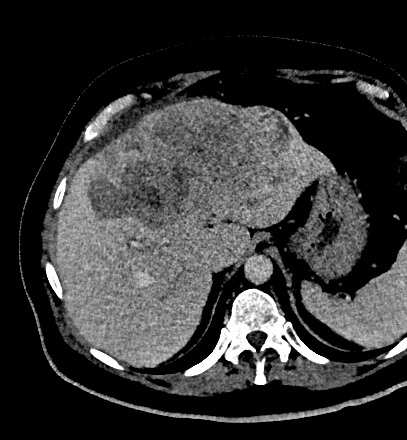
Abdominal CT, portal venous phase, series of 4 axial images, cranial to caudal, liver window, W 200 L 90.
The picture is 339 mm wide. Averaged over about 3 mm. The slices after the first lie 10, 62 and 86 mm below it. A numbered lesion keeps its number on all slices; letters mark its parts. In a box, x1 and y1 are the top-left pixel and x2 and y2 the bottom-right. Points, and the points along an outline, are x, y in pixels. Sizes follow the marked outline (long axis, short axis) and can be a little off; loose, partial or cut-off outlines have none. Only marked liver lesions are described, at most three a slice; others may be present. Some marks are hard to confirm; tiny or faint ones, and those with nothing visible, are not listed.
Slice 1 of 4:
Two marked liver lesions are seen on this slice. (1) Hypoattenuating lesion, 17.8 x 8.4 cm, in the liver, within x1=87 y1=103 x2=292 y2=228. (2) Hypoattenuating lesion, 0.7 cm, in the left liver lobe, within x1=246 y1=200 x2=254 y2=206. Lesion 2 is too small to characterize. Lesion 1's attenuation is about 70 HU; the adjacent liver is about 95 HU.
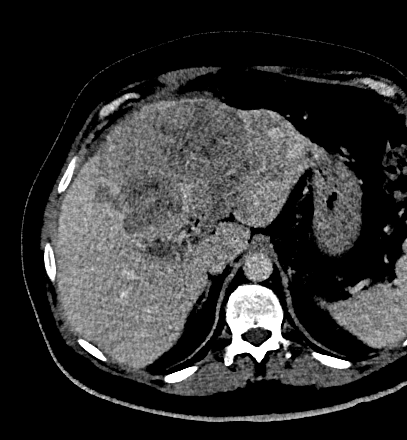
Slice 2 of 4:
This slice shows two marked liver lesions. (1) Large hypoattenuating mass in the liver, at (168, 154). (3) Hypoattenuating lesion, in the left liver lobe, at (309, 154). It is larger on the slices below. Lesion 1 is hypoattenuating to the liver parenchyma by about 20 HU (70 versus 90 HU).
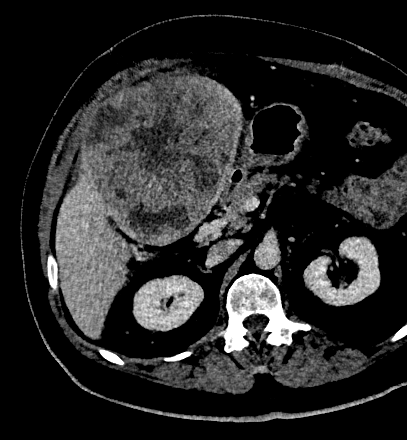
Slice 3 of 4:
(1) Rounded hypoattenuating mass in the liver, abutting the liver capsule, about 14.8 x 12.8 cm. It is hypoattenuating to the liver parenchyma by about 40 HU (60 versus 100 HU). It is partially enhancing, ranging from about 20 to 90 HU. Location on the image: x1=85 y1=76 x2=243 y2=244.
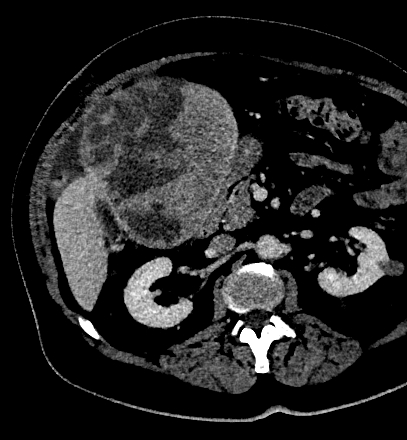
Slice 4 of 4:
(1) A hypoattenuating mass lesion is seen in the liver, abutting the liver capsule; it measures about 14.3 x 12.8 cm on this slice. It is hypoattenuating to the liver parenchyma by about 55 HU (50 versus 105 HU). It enhances only in part, measuring from about 15 to 85 HU. Location on the image: x1=80 y1=77 x2=236 y2=247.
IMPRESSION: These slices show three marked liver lesions in both lobes.